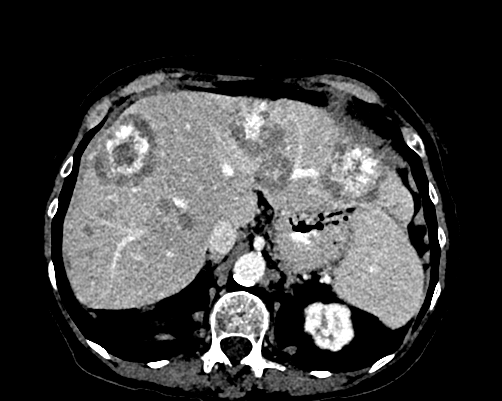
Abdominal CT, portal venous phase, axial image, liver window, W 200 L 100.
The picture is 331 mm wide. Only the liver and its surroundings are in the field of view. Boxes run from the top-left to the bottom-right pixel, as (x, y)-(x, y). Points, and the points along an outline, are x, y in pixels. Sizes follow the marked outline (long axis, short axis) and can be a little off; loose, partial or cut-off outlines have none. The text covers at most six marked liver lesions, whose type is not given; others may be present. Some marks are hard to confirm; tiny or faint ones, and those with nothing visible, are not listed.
On this image: Six focal liver lesions are marked on this slice. (1) Mass with heterogeneous enhancement, in the left lobe, subcapsular, at (361, 162). (2) 6.6 x 3.3 cm mass lesion with heterogeneous enhancement in the left lobe, outline (244, 99) (264, 102) (271, 106) (273, 112) (286, 129) (285, 151) (292, 163) (292, 171) (288, 183) (283, 189) (268, 191) (256, 184) (254, 180) (255, 168) (253, 162) (239, 148) (228, 131) (228, 112) (236, 102). (3) Mass with heterogeneous enhancement, 4.8 x 3.9 cm, in the liver, outline (129, 115) (135, 115) (143, 119) (152, 129) (154, 134) (154, 165) (151, 173) (138, 184) (119, 185) (101, 178) (93, 166) (93, 159) (98, 149) (104, 142) (107, 134) (122, 118). (4) Rounded hypoattenuating lesion, 1.1 x 1.0 cm, in the liver, outline (183, 213) (187, 213) (193, 218) (194, 223) (190, 228) (182, 227) (179, 222) (179, 216). (5) Hypoattenuating lesion, 0.7 cm, in the liver, outline (162, 200) (166, 200) (168, 202) (169, 204) (167, 208) (162, 208) (160, 206). (6) Hypoattenuating focal lesion, 0.6 cm, in the right liver lobe, outline (87, 226) (92, 231) (90, 234) (87, 234) (84, 231) (84, 228). Lesion 6 is too small to characterize. Lesion 1 ranges from about 70 to 190 HU.
Impression: Six liver lesions in both lobes on this slice.